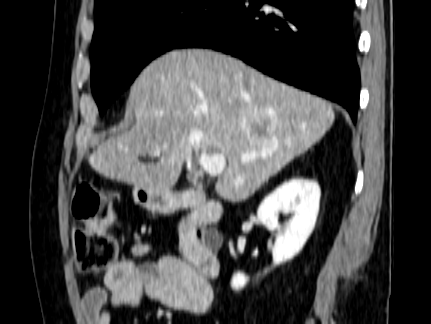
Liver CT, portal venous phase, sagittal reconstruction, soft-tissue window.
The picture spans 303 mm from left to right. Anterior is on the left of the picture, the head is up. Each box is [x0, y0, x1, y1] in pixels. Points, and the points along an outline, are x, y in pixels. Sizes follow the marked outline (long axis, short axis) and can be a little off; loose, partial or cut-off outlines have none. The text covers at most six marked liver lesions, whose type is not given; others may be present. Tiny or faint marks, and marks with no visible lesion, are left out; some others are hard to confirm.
FINDINGS: Hypoattenuating lesion in the right liver lobe, about 15 x 14 mm. Its outline runs through 254,119 267,119 267,133 263,138 254,136 254,134 251,133 250,125.
Summary: Hypoattenuating lesion, 1.5 cm, in the right liver lobe.